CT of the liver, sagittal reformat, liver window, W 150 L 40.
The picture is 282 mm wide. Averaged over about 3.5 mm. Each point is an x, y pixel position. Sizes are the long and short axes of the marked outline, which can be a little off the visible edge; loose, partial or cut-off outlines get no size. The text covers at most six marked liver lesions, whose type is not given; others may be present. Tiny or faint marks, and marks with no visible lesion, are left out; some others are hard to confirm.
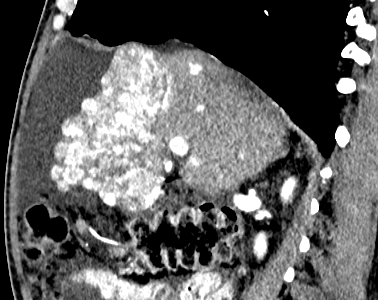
- Findings: Four marked liver lesions are seen on this plane. (1) Large hyperattenuating mass, mainly in the left lobe, at (110, 143). (2) Hyperattenuating focal lesion, in the liver, at (194, 66). (3) Hyperattenuating lesion in the liver, at (194, 161). Only its margin lies in this plane. (4) Hyperattenuating focal lesion, in the liver, at (241, 154).
- Appearance: Lesion 1's attenuation is about 85 HU; the adjacent liver is about 25 HU. It is heterogeneous.
- Impression: Multiple liver lesions. All are hyperattenuating to the liver.